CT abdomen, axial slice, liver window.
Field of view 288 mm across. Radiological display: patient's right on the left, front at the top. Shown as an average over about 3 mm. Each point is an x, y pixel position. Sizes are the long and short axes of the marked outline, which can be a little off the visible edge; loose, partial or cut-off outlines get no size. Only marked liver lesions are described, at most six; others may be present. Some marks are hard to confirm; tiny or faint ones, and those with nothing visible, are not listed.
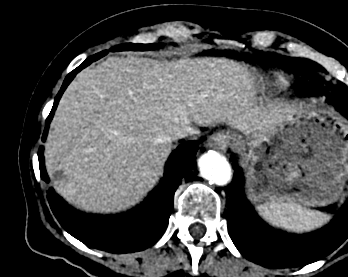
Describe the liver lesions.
This slice shows a hypoattenuating focal lesion in the right lobe, about 14 x 12 mm.
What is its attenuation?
It measures about 55 HU against about 90 HU in the liver around it.
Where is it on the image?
It lies at (59, 176).